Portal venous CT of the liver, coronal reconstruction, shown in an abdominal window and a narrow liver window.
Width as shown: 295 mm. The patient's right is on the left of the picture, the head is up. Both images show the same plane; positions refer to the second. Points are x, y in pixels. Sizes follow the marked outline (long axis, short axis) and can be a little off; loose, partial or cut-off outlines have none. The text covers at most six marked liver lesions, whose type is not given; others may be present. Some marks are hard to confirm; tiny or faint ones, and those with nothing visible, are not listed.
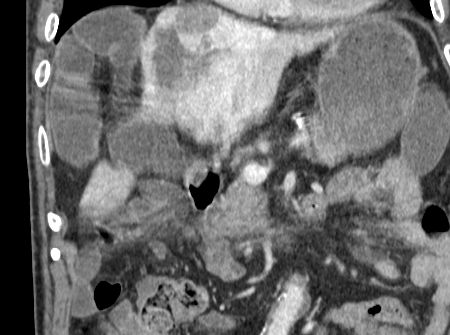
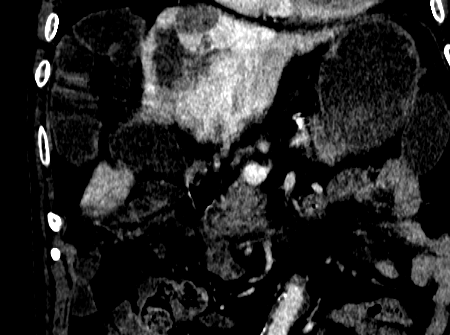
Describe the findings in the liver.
Large lobulated lesion with heterogeneous enhancement in the liver, abutting the liver capsule.
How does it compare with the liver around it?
Its values run from about 40 to 200 HU. Its outline is notched, as when neighboring lesions touch.
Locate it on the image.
It lies at (208, 55).